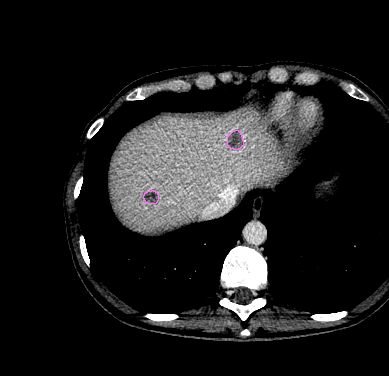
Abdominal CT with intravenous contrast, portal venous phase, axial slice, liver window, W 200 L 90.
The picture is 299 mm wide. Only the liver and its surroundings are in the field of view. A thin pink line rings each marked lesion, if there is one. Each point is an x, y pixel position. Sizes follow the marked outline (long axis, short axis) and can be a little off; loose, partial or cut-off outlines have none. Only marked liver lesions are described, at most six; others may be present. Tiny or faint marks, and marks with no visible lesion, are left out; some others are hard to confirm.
Two focal liver lesions are marked on this slice. (1) 1.4 x 1.2 cm rounded hypoattenuating, poorly enhancing lesion in the left lobe, at (235, 141). (2) 1.1 x 0.9 cm poorly enhancing, hypoattenuating focal lesion in the right lobe, at (151, 197). Lesion 1 is hypoattenuating to the liver parenchyma by about 50 HU (60 versus 110 HU).